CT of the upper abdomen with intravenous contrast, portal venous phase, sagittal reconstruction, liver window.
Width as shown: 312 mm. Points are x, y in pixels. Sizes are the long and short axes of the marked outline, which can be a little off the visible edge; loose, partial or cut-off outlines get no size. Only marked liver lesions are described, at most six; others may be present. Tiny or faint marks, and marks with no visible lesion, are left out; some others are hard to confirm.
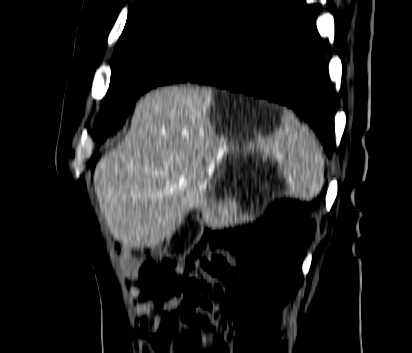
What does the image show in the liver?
This plane shows a large hypoattenuating mass lesion in the right hepatic lobe.
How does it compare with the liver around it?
It measures about 30 HU against about 85 HU in the liver around it. It could be a cluster of lesions or two adjacent lesions that have merged.
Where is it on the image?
Position: (244, 183).